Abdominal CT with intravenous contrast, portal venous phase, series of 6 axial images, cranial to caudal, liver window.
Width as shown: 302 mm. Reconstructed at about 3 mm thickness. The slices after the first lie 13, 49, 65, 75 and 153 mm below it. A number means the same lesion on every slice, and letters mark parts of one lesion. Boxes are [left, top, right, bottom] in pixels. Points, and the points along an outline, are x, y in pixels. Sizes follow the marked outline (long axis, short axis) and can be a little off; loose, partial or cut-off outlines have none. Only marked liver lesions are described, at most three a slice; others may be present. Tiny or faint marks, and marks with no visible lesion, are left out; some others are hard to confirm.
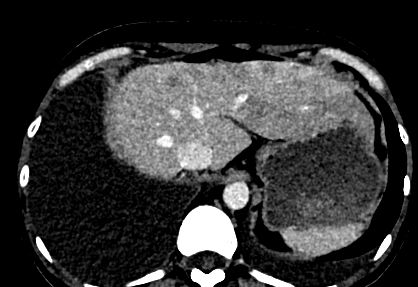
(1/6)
(1) Hypoattenuating focal lesion in the left hepatic lobe, about 0.8 cm. At this size it is too small to characterize. Location on the image: [168, 77, 177, 86].
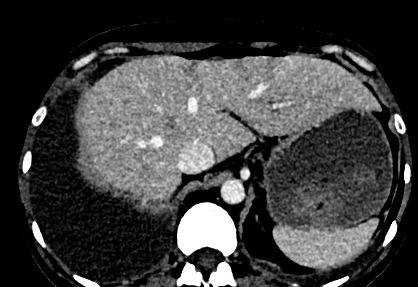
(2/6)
(2) This slice shows a hypoattenuating lesion in the left lobe. It is hypoattenuating to the liver parenchyma by about 25 HU (75 versus 100 HU). It lies at (190, 68).
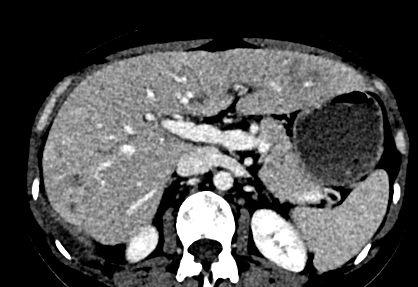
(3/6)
At least three marked liver lesions are seen on this slice. (3) Hypoattenuating lesion, 1.3 x 0.9 cm, in the left liver lobe, within [191, 93, 207, 105]. (4) 0.8 cm hypoattenuating lesion in the right liver lobe, within [70, 175, 79, 184]. (5) Hypoattenuating lesion, 0.5 cm, in the right lobe, posteriorly, within [70, 204, 74, 210]. Lesions 4 and 5 are too small to characterize. Lesion 3's attenuation is about 70 HU; the adjacent liver is about 100 HU.
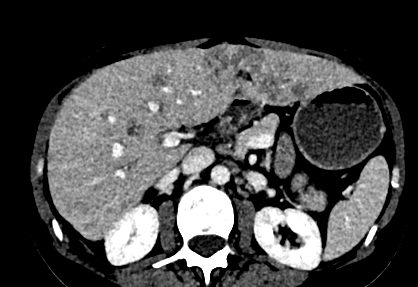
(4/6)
This slice shows five marked liver lesions. (6) Lobulated hypoattenuating lesion in the left liver lobe, abutting the liver capsule, at (218, 61). (7) Hypoattenuating lesion, in the left lobe, at (270, 84). (8) 1.1 x 1.1 cm round hypoattenuating focal lesion in the liver, within [127, 121, 141, 135]. Lesion 6 is hypoattenuating to the liver parenchyma by about 20 HU (80 versus 100 HU). It could be a cluster of lesions or two adjacent lesions that have merged.
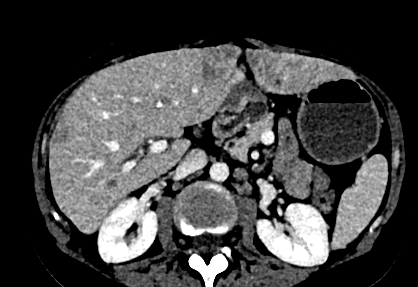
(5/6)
This slice shows at least three marked liver lesions. (6) Ovoid hypoattenuating lesion, 3.2 x 1.9 cm, in the left hepatic lobe, subcapsular, within [202, 45, 236, 82]. (9) Hypoattenuating lesion, in the right hepatic lobe, at (60, 135). It is larger on the slices below. (10) 0.7 cm hypoattenuating lesion in the right lobe, within [107, 179, 116, 187]. At this size, lesion 10 is too small to characterize. Lesion 6 is hypoattenuating to the liver parenchyma by about 20 HU (80 versus 100 HU).
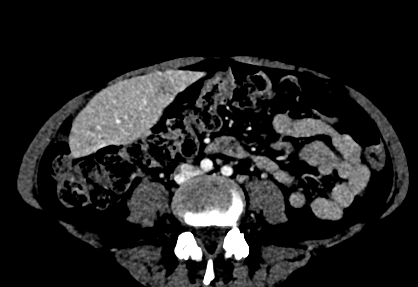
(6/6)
(11) A hypoattenuating focal lesion is seen in the liver. This slice passes near its lower end. Location on the image: (163, 88).
Conclusion: More than 15 liver lesions are marked in the scan in both lobes.